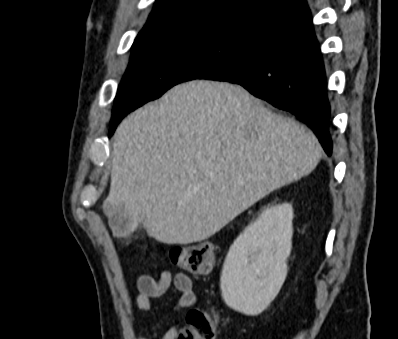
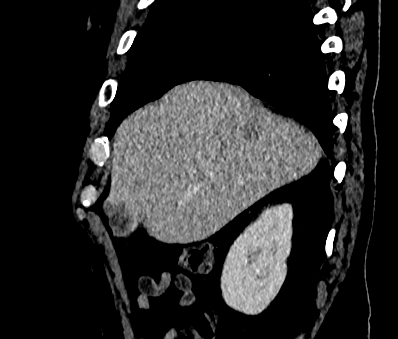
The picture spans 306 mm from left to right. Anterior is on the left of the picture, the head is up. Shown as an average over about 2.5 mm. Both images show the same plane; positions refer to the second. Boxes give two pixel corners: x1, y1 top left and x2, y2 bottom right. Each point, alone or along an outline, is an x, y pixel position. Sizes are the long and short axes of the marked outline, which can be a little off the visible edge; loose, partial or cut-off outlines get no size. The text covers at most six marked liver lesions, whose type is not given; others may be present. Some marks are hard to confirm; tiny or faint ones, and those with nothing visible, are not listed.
Liver CT, sagittal reconstruction, soft-tissue window, then liver window.
Description: This plane shows two marked liver lesions. (1) Oval hypoattenuating focal lesion, 24 x 17 mm, in the right liver lobe, subcapsular, within x1=106 y1=204 x2=130 y2=230. (2) Hypoattenuating lesion in the right lobe, at (251, 127). Lesion 1 is hypoattenuating to the liver parenchyma by about 35 HU (50 versus 85 HU).
IMPRESSION: Multiple liver lesions in the right lobe.